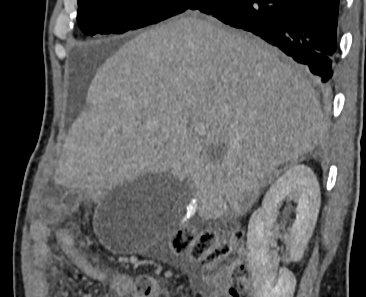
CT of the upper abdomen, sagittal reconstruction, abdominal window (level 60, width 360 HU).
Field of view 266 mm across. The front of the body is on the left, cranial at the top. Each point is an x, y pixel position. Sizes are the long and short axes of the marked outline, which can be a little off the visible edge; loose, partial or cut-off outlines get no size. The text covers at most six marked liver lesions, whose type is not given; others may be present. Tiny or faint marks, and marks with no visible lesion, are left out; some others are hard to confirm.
Two focal liver lesions are marked on this plane. (1) Hypoattenuating lesion, 18 x 14 mm, in the right lobe, at (216, 153). (2) Hypoattenuating lesion, 7 mm, in the liver, at (87, 107). Lesion 2 is too small to characterize. Lesion 1 is hypoattenuating to the liver parenchyma by about 40 HU (30 versus 70 HU).